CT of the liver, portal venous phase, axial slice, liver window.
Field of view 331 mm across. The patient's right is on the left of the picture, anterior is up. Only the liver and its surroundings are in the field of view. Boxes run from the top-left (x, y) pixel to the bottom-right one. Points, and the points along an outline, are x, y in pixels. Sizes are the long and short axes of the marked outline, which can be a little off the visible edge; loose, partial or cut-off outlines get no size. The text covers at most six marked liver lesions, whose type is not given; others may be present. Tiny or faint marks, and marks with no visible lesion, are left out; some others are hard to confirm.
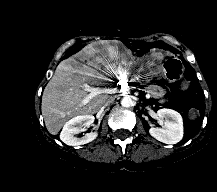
This slice shows three marked areas, which belong to two liver lesions. (1a) Large lobulated part with heterogeneous enhancement mostly in the left hepatic lobe, at (115, 53). (1b) Mildly hypoattenuating part, in the liver, at (80, 59). (2) Hypoattenuating lesion in the liver, at (101, 67). Part 1a's values run from about 50 to 120 HU. It may consist of adjoining lesions.